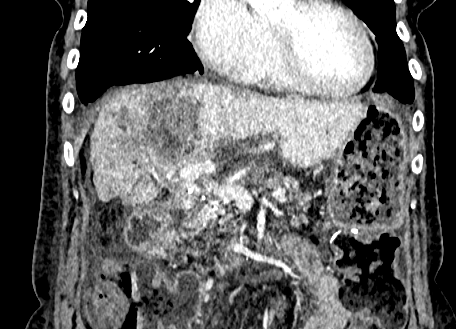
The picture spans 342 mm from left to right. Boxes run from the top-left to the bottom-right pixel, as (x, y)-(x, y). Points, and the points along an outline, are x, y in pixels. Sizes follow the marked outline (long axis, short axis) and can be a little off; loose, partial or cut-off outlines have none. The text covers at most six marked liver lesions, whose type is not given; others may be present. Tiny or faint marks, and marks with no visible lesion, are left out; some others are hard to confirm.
Abdominal CT, coronal reformat, liver window, W 150 L 40.
Description: A large hypoattenuating mass lesion is seen in the liver. It is hypoattenuating to the liver parenchyma by about 20 HU (50 versus 70 HU). Location on the image: (161, 130).
Impression: Large hypoattenuating mass lesion in the liver.